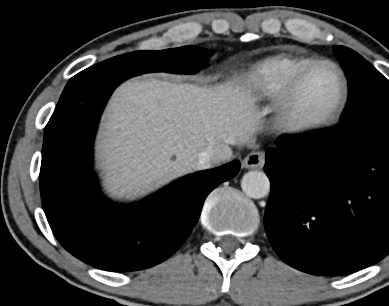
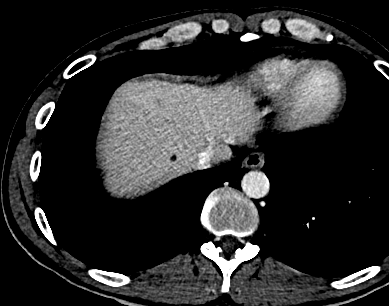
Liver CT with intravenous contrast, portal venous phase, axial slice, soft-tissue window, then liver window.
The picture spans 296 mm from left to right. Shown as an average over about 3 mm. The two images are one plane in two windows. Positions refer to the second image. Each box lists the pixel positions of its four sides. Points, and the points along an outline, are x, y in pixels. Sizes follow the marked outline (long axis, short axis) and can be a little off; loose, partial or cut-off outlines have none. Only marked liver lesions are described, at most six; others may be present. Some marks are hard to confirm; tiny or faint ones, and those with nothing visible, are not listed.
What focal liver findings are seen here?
A hypoattenuating lesion is seen in the liver; it measures about 6 mm on this slice. It is too small to characterize.
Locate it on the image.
Its edge follows (173, 154) (176, 156) (176, 158) (174, 160) (171, 160) (170, 157).